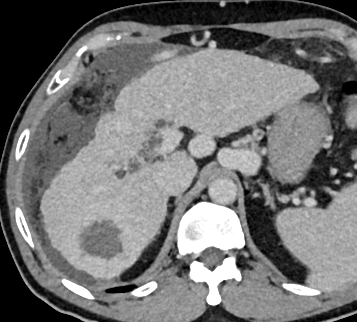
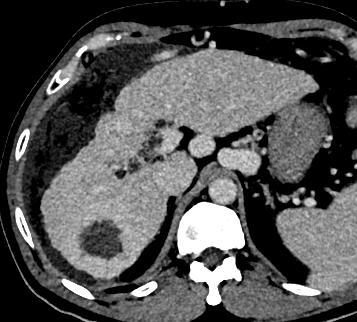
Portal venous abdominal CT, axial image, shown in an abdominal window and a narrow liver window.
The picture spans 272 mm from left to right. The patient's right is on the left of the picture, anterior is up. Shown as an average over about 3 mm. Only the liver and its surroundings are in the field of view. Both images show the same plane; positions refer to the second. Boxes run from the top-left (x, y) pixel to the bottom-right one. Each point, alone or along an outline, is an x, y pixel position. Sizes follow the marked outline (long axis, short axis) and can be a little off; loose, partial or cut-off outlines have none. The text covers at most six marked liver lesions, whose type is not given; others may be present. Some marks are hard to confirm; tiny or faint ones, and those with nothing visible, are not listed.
{"findings": "Rounded hypoattenuating lesion in the right hepatic lobe, toward the back. This slice passes near its upper end.", "appearance": "It is hypoattenuating to the liver parenchyma by about 85 HU (35 versus 120 HU). Its margin is well defined.", "position": "It lies at (103, 238).", "impression": "Rounded hypoattenuating lesion in the right hepatic lobe on this slice."}